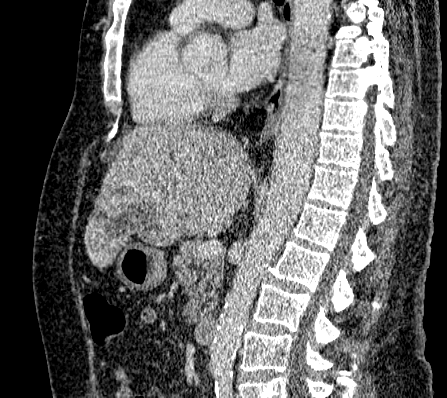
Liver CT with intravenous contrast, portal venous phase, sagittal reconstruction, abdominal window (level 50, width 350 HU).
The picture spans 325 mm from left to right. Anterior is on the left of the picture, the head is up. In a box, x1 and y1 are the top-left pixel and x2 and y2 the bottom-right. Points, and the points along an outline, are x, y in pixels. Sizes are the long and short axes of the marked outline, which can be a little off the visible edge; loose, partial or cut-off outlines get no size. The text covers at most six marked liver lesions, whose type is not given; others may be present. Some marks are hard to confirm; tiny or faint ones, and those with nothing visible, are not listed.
FINDINGS: A hypoattenuating mass lesion is seen in the left hepatic lobe, abutting the liver capsule. Its attenuation is about 45 HU; the adjacent liver is about 90 HU. It enhances only in part, measuring from about -5 to 105 HU. Position: (119, 218).
IMPRESSION: Hypoattenuating mass lesion in the left hepatic lobe on this plane.